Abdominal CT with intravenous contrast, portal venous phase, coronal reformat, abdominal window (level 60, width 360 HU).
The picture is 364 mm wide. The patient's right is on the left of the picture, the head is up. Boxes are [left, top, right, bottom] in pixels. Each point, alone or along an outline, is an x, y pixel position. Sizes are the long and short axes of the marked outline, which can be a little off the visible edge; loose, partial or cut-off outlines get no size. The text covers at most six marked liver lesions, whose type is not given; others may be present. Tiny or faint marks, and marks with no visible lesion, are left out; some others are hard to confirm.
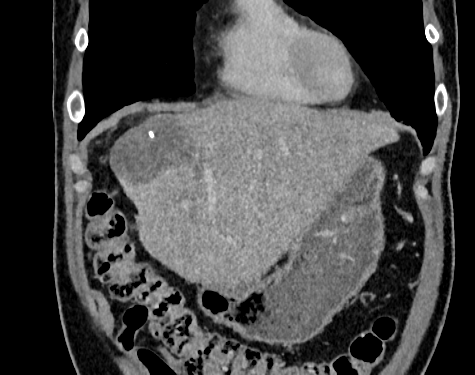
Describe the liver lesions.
This plane shows two marked areas that join into one lesion outside it. (1a) Hypoattenuating part, 64 by 39 mm, in the liver, subcapsular, outline 157,118 176,119 188,129 194,150 193,156 191,160 186,162 185,164 174,164 166,167 165,169 159,171 147,182 128,182 118,173 112,164 113,150 122,138 129,135 130,133 138,131 139,129 146,128 152,120. (1b) Poorly enhancing, hypoattenuating part in the liver, at (198, 168).
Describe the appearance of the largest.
Part 1a's attenuation is about 45 HU; the adjacent liver is about 90 HU. It contains markedly hyperattenuating material (over 500 HU) at (151, 134).